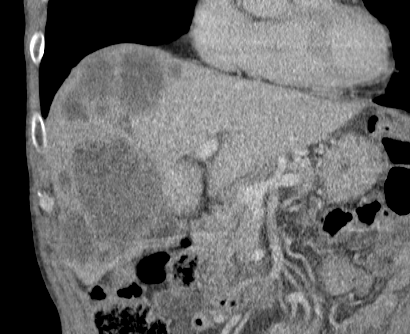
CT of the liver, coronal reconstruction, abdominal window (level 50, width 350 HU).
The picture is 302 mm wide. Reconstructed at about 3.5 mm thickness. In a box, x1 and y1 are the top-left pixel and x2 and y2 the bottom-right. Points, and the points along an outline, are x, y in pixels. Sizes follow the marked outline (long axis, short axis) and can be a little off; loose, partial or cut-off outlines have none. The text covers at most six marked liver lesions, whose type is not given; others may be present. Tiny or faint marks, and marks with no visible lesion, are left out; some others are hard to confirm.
FINDINGS: One marked liver lesion appears as three separate parts on this plane. (1a) Hypoattenuating part, 104 x 83 mm, in the right lobe, outline 90,130 123,133 138,151 149,156 161,177 164,204 160,223 144,241 135,242 126,252 106,263 81,265 56,256 53,235 65,209 79,210 72,194 58,184 58,178 65,167 66,156. (1b) 82 x 48 mm hypoattenuating part in the right lobe, outline 132,50 152,54 160,64 164,87 155,104 140,112 132,113 114,102 104,116 92,114 87,121 65,119 61,113 61,103 64,96 76,85 83,62 94,56 119,57. (1c) Rounded hypoattenuating part, 11 x 9 mm, in the liver, outline 176,62 180,64 180,72 177,76 171,75 169,72 169,67. Part 1a measures about 35 HU against about 75 HU in the liver around it.